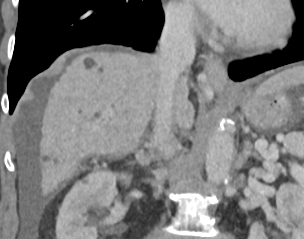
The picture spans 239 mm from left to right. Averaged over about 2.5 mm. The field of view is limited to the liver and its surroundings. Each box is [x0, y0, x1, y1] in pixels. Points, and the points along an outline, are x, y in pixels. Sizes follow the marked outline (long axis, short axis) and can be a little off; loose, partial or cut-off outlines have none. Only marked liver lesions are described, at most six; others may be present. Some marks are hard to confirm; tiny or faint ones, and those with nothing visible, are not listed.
Portal venous liver CT, coronal reformatted image, soft-tissue window, W 400 L 40.
FINDINGS: Four marked liver lesions are seen on this plane. (1) Hypoattenuating lesion, 10 x 10 mm, in the right lobe, within [84, 57, 95, 68]. (2) 4 mm hypoattenuating lesion in the right lobe, within [99, 68, 102, 72]. (3) Hypoattenuating lesion, 3 mm, in the right lobe, within [54, 159, 57, 162]. (4) Hypoattenuating focal lesion, in the right liver lobe, at (46, 158). At this size, lesions 2 and 3 are too small to characterize. Lesion 1's attenuation is about 5 HU; the adjacent liver is about 90 HU. It is well circumscribed.
Conclusion: Multiple liver lesions in the right lobe, up to 1.0 cm here. All are hypoattenuating to the liver.